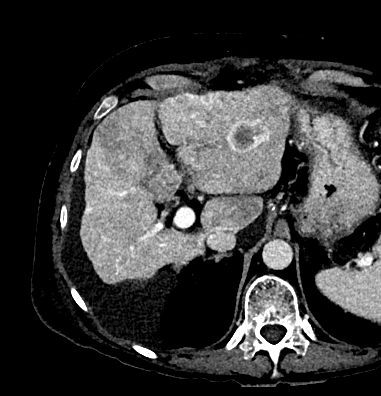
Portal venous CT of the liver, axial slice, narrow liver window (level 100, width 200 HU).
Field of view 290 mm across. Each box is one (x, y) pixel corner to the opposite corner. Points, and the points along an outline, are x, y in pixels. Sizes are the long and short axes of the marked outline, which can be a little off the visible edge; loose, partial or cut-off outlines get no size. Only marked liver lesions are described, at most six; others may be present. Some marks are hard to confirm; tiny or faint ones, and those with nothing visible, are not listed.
This slice shows three marked areas, which belong to two liver lesions. (1a) Hypoattenuating part mostly in the right hepatic lobe, at (154, 178). (1b) Hypoattenuating part in the right liver lobe, toward the front, at (109, 134). (2) Hypoattenuating focal lesion, in the left lobe, at (244, 136). Part 1a's attenuation is about 100 HU; the adjacent liver is about 120 HU.